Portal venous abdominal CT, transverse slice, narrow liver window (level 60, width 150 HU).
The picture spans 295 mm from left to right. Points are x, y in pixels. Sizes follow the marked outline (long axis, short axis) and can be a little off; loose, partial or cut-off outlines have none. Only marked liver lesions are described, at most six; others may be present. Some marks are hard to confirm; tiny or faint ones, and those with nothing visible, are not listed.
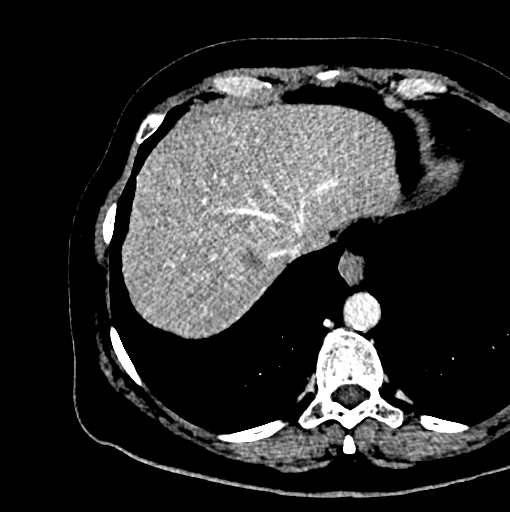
FINDINGS: A hypoattenuating lesion is seen in the liver; it measures about 1.4 x 1.0 cm on this slice. It is hypoattenuating to the liver parenchyma by about 25 HU (55 versus 80 HU). It lies at (250, 259).
Impression: Hypoattenuating lesion, 1.4 cm, in the liver.